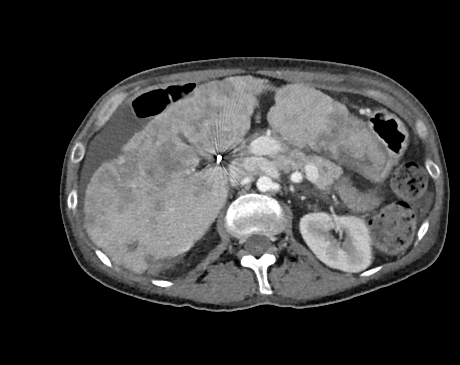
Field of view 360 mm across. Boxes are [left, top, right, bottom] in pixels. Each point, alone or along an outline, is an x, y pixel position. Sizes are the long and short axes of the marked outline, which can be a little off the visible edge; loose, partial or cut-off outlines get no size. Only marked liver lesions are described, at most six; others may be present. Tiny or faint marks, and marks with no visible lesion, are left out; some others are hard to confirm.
Liver CT, transverse slice, soft-tissue window.
This slice shows four marked liver lesions. (1) Large hypoattenuating mass lesion mostly in the right hepatic lobe, at (158, 158). (2) Lobulated hypoattenuating mass lesion, mainly in the left lobe, at (341, 128). This slice passes near its lower end. (3) 22 by 14 mm ovoid hypoattenuating lesion mostly in the left hepatic lobe, outline 225,81 230,82 234,87 234,94 231,97 222,98 216,95 213,91 208,93 207,92 217,84. (4) Hypoattenuating focal lesion, 11 by 9 mm, in the right hepatic lobe, posteriorly, outline 130,241 138,242 137,248 133,251 129,251 126,248 126,244. Lesion 1 is hypoattenuating to the liver parenchyma by about 20 HU (85 versus 105 HU). Its outline is notched, as when neighboring lesions touch.